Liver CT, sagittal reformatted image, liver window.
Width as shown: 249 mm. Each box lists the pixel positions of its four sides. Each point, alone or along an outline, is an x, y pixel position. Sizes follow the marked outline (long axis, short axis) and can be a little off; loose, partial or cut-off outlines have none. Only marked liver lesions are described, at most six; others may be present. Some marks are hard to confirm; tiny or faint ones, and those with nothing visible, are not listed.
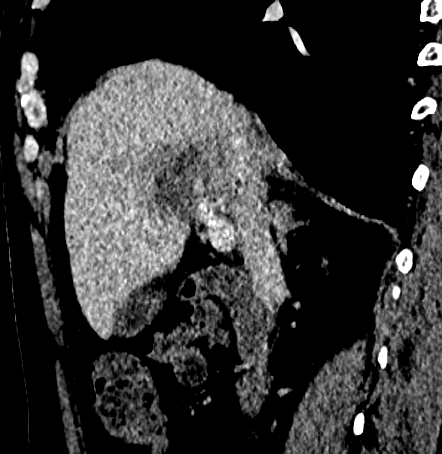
{"findings": "This plane shows a hypoattenuating lesion in the liver.", "appearance": "Its attenuation is about 65 HU; the adjacent liver is about 95 HU. Its attenuation is heterogeneous, from about 30 to 95 HU.", "position": "(175, 177).", "impression": "Hypoattenuating lesion in the liver on this plane."}